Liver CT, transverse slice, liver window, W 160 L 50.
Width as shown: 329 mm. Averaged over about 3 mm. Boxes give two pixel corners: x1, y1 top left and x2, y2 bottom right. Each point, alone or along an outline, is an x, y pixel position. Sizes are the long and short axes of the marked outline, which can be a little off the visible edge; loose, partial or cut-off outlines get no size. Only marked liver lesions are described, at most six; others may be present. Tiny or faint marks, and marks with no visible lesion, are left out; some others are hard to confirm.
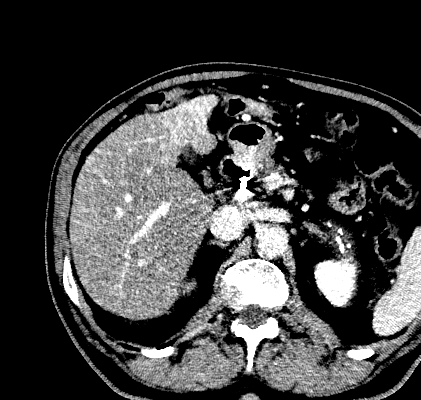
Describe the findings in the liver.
This slice shows a lesion in the liver. This slice passes near its lower end.
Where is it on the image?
It lies at (188, 129).